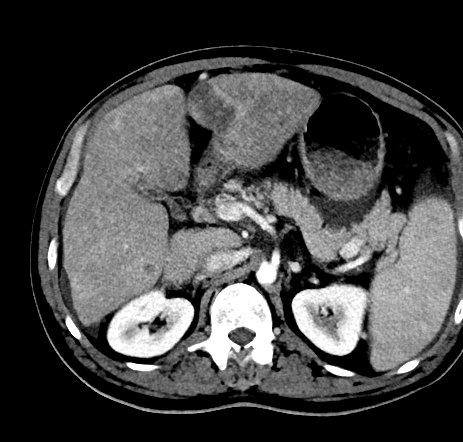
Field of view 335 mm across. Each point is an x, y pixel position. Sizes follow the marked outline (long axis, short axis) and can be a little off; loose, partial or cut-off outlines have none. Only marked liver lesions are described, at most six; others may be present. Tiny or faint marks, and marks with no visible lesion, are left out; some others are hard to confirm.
CT abdomen, transverse slice, liver window.
Description: This slice shows at least two marked liver lesions. (1) Oval hypoattenuating mass lesion, 40 x 25 mm, in the left lobe, at (215, 113). (2) 8 mm hypoattenuating lesion in the right hepatic lobe, at (148, 268). At this size, lesion 2 is too small to characterize. Lesion 1's attenuation is about 40 HU; the adjacent liver is about 70 HU.
Impression: Multiple liver lesions in both lobes, up to 4.0 cm here.